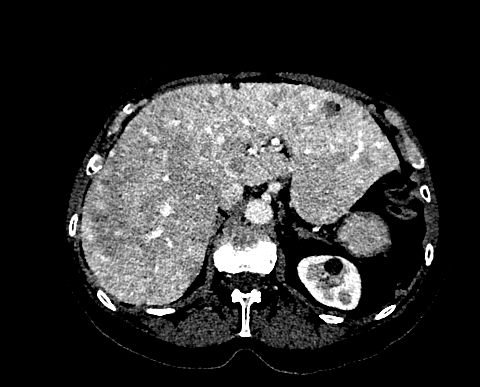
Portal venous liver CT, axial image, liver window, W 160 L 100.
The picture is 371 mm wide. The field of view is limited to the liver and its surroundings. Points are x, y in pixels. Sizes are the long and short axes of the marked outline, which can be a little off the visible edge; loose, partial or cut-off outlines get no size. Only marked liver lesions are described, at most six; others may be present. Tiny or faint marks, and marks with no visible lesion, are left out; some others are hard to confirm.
{"findings": "At least four marked liver lesions are seen on this slice. (1) Slightly hypoattenuating lesion in the right hepatic lobe, at (102, 238). (2) 15 by 13 mm round hypoattenuating lesion in the left liver lobe, at (330, 109). (3) 13 by 12 mm rounded hypoattenuating lesion in the liver, at (237, 165). (4) Hypoattenuating focal lesion, in the left lobe, at (281, 93). It is larger on the slices above.", "appearance": "Lesion 1 is hypoattenuating to the liver parenchyma by about 15 HU (100 versus 115 HU).", "impression": "Multiple liver lesions in both lobes. All are hypoattenuating to the liver."}